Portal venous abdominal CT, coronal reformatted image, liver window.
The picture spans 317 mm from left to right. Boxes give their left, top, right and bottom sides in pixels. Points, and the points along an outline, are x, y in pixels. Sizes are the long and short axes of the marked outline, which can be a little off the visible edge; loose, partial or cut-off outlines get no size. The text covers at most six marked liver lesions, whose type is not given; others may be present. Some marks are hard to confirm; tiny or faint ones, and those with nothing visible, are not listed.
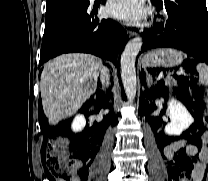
Description: Rounded hypoattenuating lesion in the right lobe, about 2.4 x 2.1 cm. Its attenuation is about 70 HU; the adjacent liver is about 95 HU. Its outline runs through (87, 77) (92, 77) (92, 78) (95, 80) (95, 87) (93, 89) (93, 90) (91, 91) (86, 91) (84, 90) (82, 86) (83, 81) (85, 79) (86, 79).
Summary: Rounded hypoattenuating lesion in the right lobe, 2.4 cm on this plane.